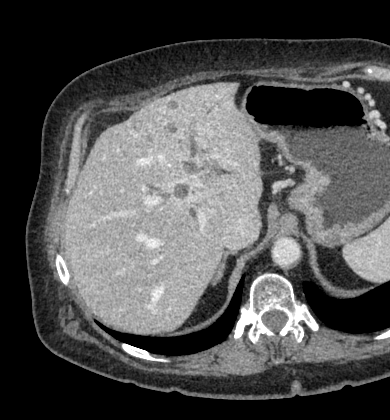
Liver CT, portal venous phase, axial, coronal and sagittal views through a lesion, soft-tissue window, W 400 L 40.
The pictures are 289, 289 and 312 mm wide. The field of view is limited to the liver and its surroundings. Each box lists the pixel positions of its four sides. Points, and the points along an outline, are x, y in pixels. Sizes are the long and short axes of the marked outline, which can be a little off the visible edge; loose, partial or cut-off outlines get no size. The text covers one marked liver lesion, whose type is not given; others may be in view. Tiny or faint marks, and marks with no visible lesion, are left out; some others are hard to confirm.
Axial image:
A round hypoattenuating focal lesion is seen in the right hepatic lobe; it measures about 1.0 x 1.0 cm on this slice. It measures about 40 HU against about 130 HU in the liver around it. Its margin is well defined. Outline: (180, 184) (187, 187) (187, 192) (183, 196) (179, 196) (175, 193) (175, 187).
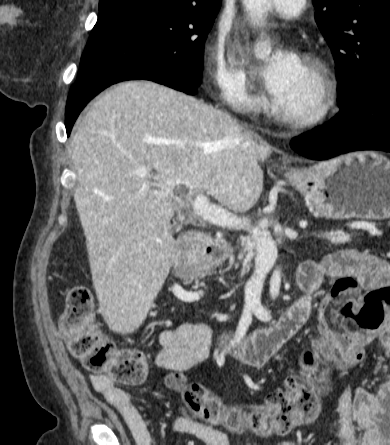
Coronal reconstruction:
1.1 x 1.0 cm. Its outline runs through (178, 185) (184, 185) (187, 187) (188, 192) (184, 197) (179, 197) (175, 194) (174, 189).
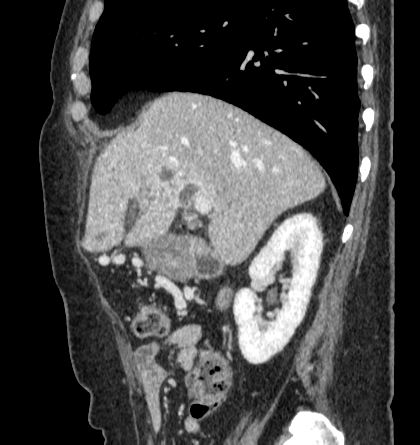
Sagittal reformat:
1.3 x 0.9 cm. Its outline runs through (186, 185) (194, 185) (196, 187) (195, 192) (190, 197) (182, 196) (182, 191).
Conclusion: Round hypoattenuating focal lesion in the right hepatic lobe.